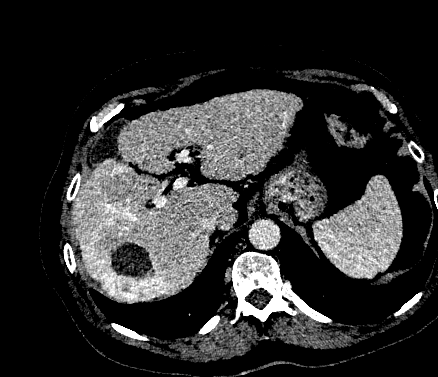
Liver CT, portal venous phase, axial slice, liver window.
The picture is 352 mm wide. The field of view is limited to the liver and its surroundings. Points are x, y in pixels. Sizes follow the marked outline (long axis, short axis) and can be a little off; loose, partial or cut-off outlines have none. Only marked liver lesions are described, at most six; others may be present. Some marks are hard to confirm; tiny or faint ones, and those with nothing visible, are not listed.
Findings: Two focal liver lesions are marked on this slice. (1) 34 x 27 mm hypoattenuating lesion in the right liver lobe, posteriorly, at (131, 260). (2) Rounded hypoattenuating lesion, 26 x 22 mm, in the right hepatic lobe, at (119, 188). Lesion 1 measures about 25 HU against about 115 HU in the liver around it. Its margin is well defined.
IMPRESSION: Multiple liver lesions in the right lobe, up to 3.4 cm here.